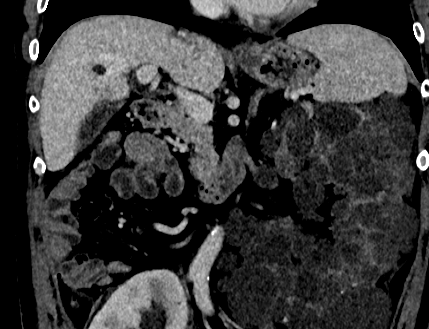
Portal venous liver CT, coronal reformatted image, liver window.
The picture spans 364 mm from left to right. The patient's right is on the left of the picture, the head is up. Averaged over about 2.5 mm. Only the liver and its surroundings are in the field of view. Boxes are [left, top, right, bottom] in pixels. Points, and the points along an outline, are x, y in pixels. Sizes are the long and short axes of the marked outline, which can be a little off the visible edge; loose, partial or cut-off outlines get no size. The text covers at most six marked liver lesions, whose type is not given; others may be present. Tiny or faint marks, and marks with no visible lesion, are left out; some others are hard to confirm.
On this image: This plane shows a hypoattenuating lesion in the right lobe, about 1.2 x 1.0 cm. It measures about 15 HU against about 115 HU in the liver around it. It is well circumscribed. Its outline runs through 97,64 105,67 105,72 103,75 96,75 92,70 92,67.
Impression: Hypoattenuating lesion in the right lobe, 1.2 cm on this plane.